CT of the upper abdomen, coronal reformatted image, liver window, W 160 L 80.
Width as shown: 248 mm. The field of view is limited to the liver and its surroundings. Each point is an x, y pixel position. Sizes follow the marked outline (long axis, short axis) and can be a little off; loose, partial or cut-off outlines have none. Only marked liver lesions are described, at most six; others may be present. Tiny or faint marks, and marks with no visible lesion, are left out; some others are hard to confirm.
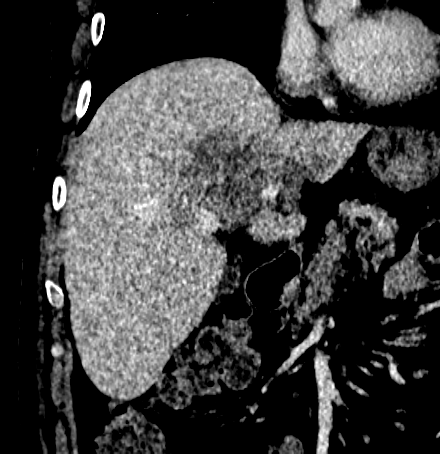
{"findings": "A large hypoattenuating lesion is seen in the liver.", "appearance": "It is hypoattenuating to the liver parenchyma by about 35 HU (60 versus 95 HU). It is heterogeneous, ranging from about 25 to 95 HU. It could be a cluster of lesions or two adjacent lesions that have merged.", "position": "(248, 183).", "impression": "Large hypoattenuating lesion in the liver on this plane."}